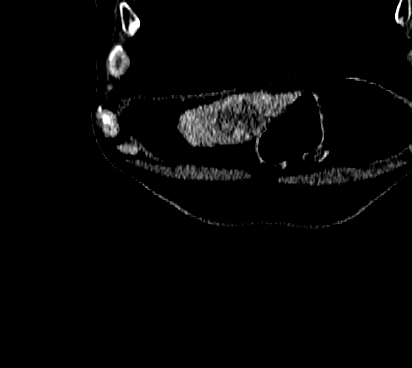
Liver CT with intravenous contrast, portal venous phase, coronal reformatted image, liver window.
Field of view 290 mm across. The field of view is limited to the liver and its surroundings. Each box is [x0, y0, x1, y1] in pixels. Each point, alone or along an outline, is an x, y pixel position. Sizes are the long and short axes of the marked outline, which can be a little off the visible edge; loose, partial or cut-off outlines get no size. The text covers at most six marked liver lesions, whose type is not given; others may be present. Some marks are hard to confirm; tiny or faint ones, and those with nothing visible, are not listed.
FINDINGS: A round mass is seen in the left liver lobe, subcapsular; it measures about 33 by 29 mm on this plane. It is partially enhancing, ranging from about 35 to 100 HU. Its edge follows 233,99 250,99 250,101 255,104 258,111 259,122 257,127 250,135 250,137 243,139 242,142 233,142 233,140 229,137 223,137 217,127 218,111 225,104 232,102.
Conclusion: Round mass in the left liver lobe, up to 3.3 cm here.